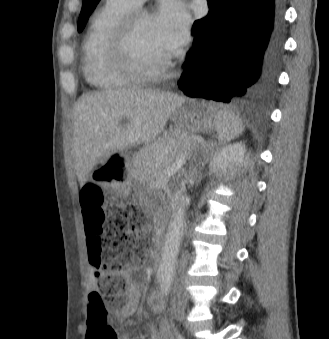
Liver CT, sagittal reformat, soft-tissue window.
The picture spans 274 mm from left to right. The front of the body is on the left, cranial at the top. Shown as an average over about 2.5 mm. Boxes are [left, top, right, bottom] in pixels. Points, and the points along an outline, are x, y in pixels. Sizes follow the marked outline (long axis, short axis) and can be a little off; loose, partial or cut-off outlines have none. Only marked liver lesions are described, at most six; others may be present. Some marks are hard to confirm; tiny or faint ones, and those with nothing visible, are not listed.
FINDINGS: There is a rounded hypoattenuating focal lesion in the left hepatic lobe, measuring about 1.1 x 1.0 cm. Its attenuation is about 40 HU; the adjacent liver is about 95 HU. Outline: 121,116 127,116 130,120 129,124 124,128 118,125.
Summary: Rounded hypoattenuating focal lesion in the left hepatic lobe, up to 1.1 cm here.